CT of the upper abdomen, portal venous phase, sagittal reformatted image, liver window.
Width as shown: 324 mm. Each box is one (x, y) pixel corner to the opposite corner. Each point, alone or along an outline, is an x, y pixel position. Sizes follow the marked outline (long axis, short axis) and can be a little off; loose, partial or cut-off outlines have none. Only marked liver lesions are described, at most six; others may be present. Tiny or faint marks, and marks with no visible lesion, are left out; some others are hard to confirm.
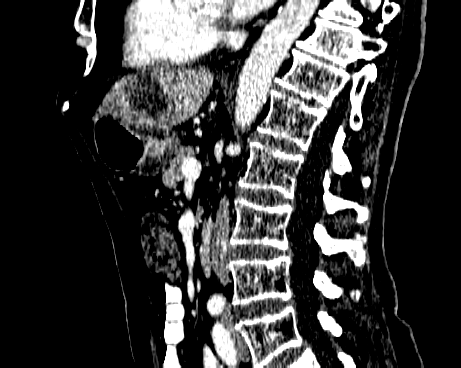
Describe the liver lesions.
Hypoattenuating lesion in the left lobe.
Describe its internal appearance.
It is hypoattenuating to the liver parenchyma by about 50 HU (55 versus 105 HU). It enhances only in part, measuring from about 20 to 95 HU.
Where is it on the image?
Location on the image: (145, 95).